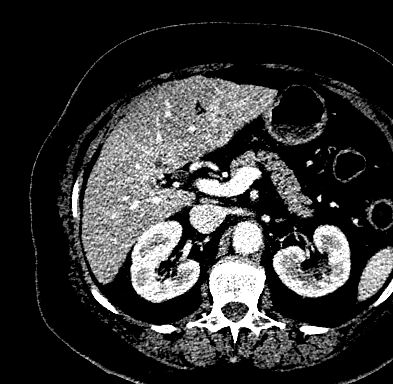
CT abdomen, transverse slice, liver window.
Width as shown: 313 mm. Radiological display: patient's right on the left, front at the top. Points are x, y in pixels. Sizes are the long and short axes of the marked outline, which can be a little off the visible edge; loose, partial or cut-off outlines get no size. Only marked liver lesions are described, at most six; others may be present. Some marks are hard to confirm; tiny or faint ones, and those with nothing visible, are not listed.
On this image: Hypoattenuating lesion in the liver. It is larger on the slices below. It lies at (159, 163).
IMPRESSION: Hypoattenuating lesion in the liver.